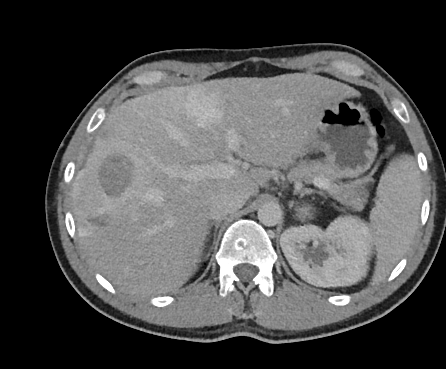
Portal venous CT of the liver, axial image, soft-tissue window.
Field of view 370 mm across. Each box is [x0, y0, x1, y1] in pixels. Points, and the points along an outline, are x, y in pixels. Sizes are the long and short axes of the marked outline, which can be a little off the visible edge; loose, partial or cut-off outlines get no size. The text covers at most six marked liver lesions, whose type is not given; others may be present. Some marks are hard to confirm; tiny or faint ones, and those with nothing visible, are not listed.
Findings: Two focal liver lesions are marked on this slice. (1) Large mass with heterogeneous enhancement in the right liver lobe, at (111, 176). This slice passes near its lower end. (2) Lesion in the liver, at (212, 143). Lesion 1 ranges from about 45 to 105 HU.
IMPRESSION: Multiple liver lesions.